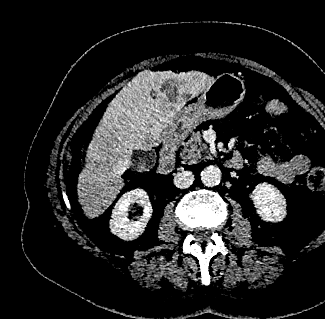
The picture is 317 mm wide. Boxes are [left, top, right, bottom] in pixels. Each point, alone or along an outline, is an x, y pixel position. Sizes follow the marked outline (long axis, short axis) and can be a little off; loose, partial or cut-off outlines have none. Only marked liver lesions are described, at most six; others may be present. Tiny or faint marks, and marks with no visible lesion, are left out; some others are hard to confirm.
CT of the liver, portal venous phase, axial slice, narrow liver window (level 60, width 160 HU).
Findings: This slice shows two marked liver lesions. (1) Lobulated hypoattenuating, poorly enhancing lesion, mainly in the left lobe, at (171, 87). This slice passes near its lower end. (2) Hypoattenuating lesion in the liver, at (148, 140). It is larger on the slices below. Lesion 1 is hypoattenuating to the liver parenchyma by about 35 HU (45 versus 80 HU). It could be a cluster of lesions or two adjacent lesions that have merged.
Conclusion: Multiple liver lesions.